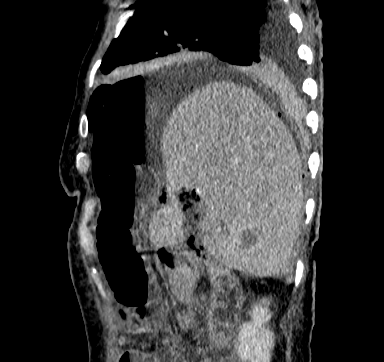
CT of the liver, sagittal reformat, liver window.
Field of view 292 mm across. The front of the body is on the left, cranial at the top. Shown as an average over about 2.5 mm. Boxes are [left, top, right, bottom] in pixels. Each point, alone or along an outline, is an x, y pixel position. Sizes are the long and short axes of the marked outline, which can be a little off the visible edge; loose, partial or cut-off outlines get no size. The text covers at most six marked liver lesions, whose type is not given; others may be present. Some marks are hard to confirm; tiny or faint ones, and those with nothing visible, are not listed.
Description: A hypoattenuating lesion is seen in the right lobe; it measures about 17 x 13 mm on this plane. It is hypoattenuating to the liver parenchyma by about 30 HU (40 versus 70 HU). Position: [240, 229, 257, 248].
Summary: Hypoattenuating lesion in the right lobe, up to 1.7 cm here.